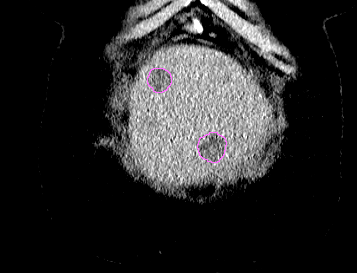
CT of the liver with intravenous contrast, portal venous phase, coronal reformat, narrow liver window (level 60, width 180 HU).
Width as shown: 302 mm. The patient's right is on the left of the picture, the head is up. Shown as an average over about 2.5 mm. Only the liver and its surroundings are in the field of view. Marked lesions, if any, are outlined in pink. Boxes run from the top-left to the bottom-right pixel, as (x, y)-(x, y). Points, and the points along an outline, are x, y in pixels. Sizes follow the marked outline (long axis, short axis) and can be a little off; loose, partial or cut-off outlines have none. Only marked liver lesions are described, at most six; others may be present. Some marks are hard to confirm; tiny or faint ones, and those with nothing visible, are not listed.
{"findings": "Two focal liver lesions are marked on this plane. (1) 25 by 24 mm hypoattenuating, poorly enhancing lesion in the liver, at (211, 147). (2) Round hypoattenuating focal lesion, 20 by 19 mm, in the liver, at (159, 79).", "appearance": "Lesion 1 is hypoattenuating to the liver parenchyma by about 30 HU (55 versus 85 HU).", "impression": "Two liver lesions, the largest 2.5 cm on this plane."}